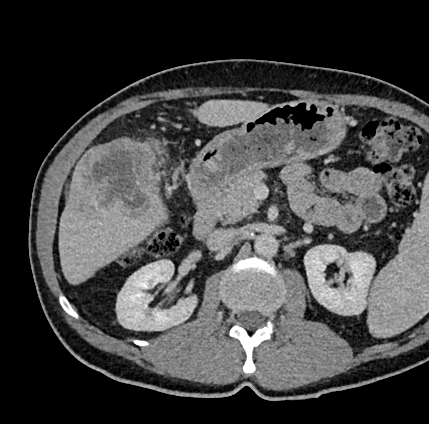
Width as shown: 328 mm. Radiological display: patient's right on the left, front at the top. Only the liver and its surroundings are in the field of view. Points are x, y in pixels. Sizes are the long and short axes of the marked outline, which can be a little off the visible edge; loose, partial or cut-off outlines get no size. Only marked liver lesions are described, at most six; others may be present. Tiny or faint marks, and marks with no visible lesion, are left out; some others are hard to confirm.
CT abdomen with intravenous contrast, portal venous phase, transverse slice, soft-tissue window, W 350 L 50.
FINDINGS: This slice shows a large hypoattenuating lesion in the right hepatic lobe. It is larger on the slices above. It measures about 50 HU against about 85 HU in the liver around it. It is partially enhancing, ranging from about 15 to 85 HU. Position: (120, 174).
Impression: Large hypoattenuating lesion in the right hepatic lobe.